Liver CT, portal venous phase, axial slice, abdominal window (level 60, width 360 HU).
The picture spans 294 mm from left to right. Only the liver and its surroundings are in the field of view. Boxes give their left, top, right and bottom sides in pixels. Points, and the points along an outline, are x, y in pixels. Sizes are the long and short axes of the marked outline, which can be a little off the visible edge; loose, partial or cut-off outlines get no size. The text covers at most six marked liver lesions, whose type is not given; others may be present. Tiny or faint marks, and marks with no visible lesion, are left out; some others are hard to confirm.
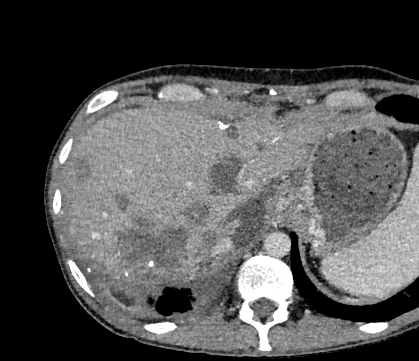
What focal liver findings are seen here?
There are seven marked areas on this slice; they are parts of five liver lesions. (1a) 5.3 x 3.7 cm hypoattenuating, poorly enhancing part in the right liver lobe, posteriorly, within left=114, top=216, right=188, bottom=270. (1b) 3.2 x 2.4 cm ovoid hypoattenuating part in the liver, within left=208, top=155, right=241, bottom=195. (1c) 1.8 x 1.5 cm round hypoattenuating, poorly enhancing part in the right liver lobe, within left=185, top=203, right=209, bottom=223. (2) Poorly enhancing, hypoattenuating focal lesion, in the right lobe, at (82, 167). It is larger on the slices below. (3) Rounded hypoattenuating, poorly enhancing focal lesion, 1.2 x 1.0 cm, in the right liver lobe, within left=115, top=194, right=130, bottom=209. (4) 0.8 cm hypoattenuating lesion in the liver, within left=205, top=234, right=215, bottom=244. At this size, lesion 4 is too small to characterize.
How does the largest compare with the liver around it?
Part 1a's attenuation is about 40 HU; the adjacent liver is about 90 HU.